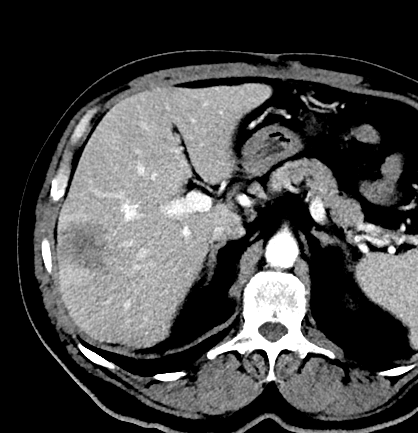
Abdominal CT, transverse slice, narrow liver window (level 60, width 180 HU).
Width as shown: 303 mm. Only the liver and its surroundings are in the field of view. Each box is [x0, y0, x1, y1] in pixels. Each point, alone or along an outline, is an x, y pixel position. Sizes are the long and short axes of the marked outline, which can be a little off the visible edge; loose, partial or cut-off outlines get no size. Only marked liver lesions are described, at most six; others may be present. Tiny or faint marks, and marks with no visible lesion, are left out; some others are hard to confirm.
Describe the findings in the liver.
This slice shows a rounded hypoattenuating mass in the right liver lobe, about 4.0 x 3.5 cm.
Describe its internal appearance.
It is hypoattenuating to the liver parenchyma by about 25 HU (65 versus 90 HU).
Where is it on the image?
Its outline runs through 85,222 98,224 106,230 105,238 107,244 104,257 104,265 100,269 91,270 79,266 67,260 60,254 62,230 71,223.